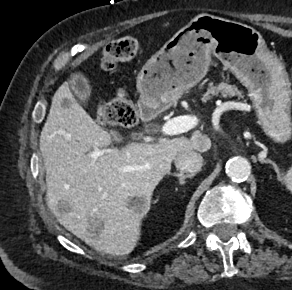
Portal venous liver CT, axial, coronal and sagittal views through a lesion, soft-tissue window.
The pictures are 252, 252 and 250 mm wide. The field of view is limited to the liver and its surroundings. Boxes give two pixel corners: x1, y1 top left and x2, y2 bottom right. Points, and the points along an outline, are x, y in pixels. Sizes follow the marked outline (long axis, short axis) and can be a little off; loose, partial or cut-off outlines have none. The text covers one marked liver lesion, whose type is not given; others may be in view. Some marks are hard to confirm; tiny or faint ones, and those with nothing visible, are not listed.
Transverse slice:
There is a poorly enhancing, hypoattenuating lesion in the right hepatic lobe, posteriorly, measuring about 18 by 15 mm. It measures about 50 HU against about 120 HU in the liver around it. Position: x1=126 y1=195 x2=146 y2=212.
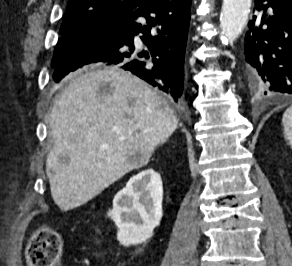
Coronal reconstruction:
18 by 17 mm. It lies within x1=126 y1=147 x2=146 y2=165.
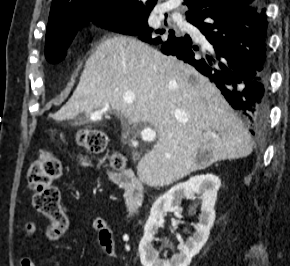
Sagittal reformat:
18 by 16 mm. Position: x1=195 y1=147 x2=212 y2=165.
IMPRESSION: The lesion is 1.8 x 1.6 x 1.6 cm in extent (transverse x anteroposterior x craniocaudal), about 2.3 mL.